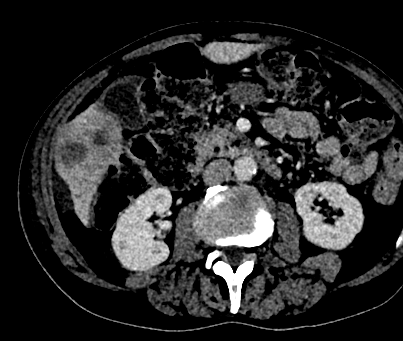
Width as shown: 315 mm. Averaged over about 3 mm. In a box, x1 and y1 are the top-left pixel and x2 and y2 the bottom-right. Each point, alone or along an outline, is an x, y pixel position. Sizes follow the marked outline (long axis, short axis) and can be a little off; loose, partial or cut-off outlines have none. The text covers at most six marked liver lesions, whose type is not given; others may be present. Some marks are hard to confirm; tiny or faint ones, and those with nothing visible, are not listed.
Abdominal CT, portal venous phase, axial image, liver window, W 150 L 80.
On this image: One marked liver lesion appears as two separate parts on this slice. (1a) Hypoattenuating part, in the right hepatic lobe, at (69, 152). This slice passes near its lower end. (1b) Hypoattenuating part in the right hepatic lobe, at (105, 136). It is larger on the slices above. Part 1a's attenuation is about 45 HU; the adjacent liver is about 75 HU.